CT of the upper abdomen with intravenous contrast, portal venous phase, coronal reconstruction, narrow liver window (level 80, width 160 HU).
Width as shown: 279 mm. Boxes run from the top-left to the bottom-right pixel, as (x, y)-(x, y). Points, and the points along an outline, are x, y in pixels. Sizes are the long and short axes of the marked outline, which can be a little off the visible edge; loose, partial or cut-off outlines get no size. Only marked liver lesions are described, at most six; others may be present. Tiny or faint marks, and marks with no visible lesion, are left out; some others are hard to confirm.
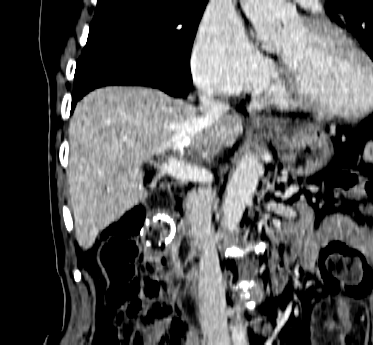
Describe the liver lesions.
There is a hypoattenuating lesion in the liver.
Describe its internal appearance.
Its attenuation is about 65 HU; the adjacent liver is about 105 HU.
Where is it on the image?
It lies at (197, 157).